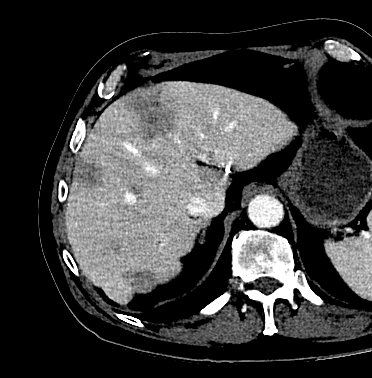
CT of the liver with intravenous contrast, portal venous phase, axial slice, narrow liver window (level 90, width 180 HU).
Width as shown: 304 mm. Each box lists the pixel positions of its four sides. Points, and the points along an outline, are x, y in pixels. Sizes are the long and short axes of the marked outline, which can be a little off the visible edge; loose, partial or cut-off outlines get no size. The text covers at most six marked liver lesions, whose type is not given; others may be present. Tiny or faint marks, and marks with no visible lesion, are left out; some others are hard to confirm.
Three marked liver lesions are seen on this slice. (1) 45 by 39 mm hypoattenuating lesion mostly in the right hepatic lobe, within left=126, top=87, right=175, bottom=139. (2) Rounded hypoattenuating lesion, 28 by 24 mm, in the right lobe, within left=74, top=158, right=103, bottom=188. (3) Hypoattenuating focal lesion, in the right liver lobe, posteriorly, at (136, 278). Lesion 1 measures about 85 HU against about 115 HU in the liver around it.